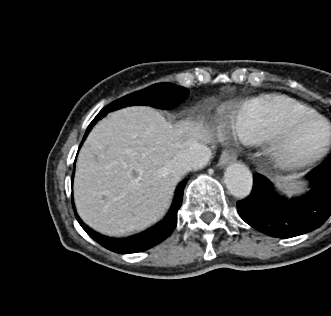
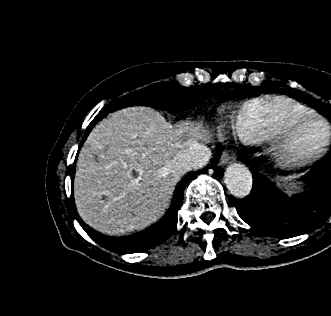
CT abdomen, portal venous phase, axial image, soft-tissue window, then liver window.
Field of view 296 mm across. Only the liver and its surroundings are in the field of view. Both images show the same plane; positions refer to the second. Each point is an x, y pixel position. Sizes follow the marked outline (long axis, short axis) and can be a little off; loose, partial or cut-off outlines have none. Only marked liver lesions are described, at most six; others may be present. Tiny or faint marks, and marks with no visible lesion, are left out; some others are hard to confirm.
- Findings: Three focal liver lesions are marked on this slice. (1) 7 mm hypoattenuating lesion in the right lobe, at (134, 174). (2) Hypoattenuating lesion, 4 mm, in the right liver lobe, at (103, 197). (3) 4 mm hypoattenuating lesion in the right liver lobe, at (96, 158). At this size, all are too small to characterize.
- Impression: Three liver lesions in the right lobe, the largest 7 mm on this slice. All are hypoattenuating to the liver.